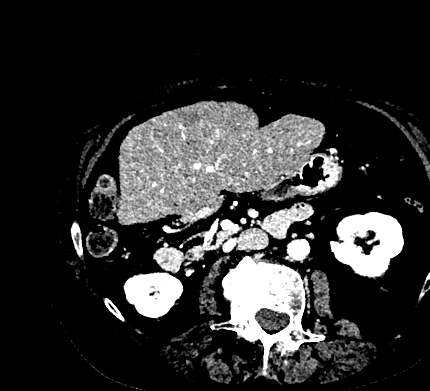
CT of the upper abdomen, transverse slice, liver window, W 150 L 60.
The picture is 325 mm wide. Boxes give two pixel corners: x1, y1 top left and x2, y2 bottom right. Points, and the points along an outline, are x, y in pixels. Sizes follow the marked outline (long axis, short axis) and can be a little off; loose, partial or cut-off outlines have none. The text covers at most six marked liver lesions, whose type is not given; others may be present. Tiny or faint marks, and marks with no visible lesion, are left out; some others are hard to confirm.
There is a hypoattenuating focal lesion in the liver, measuring about 13 by 10 mm. It measures about 55 HU against about 75 HU in the liver around it. Location on the image: x1=182 y1=111 x2=198 y2=124.